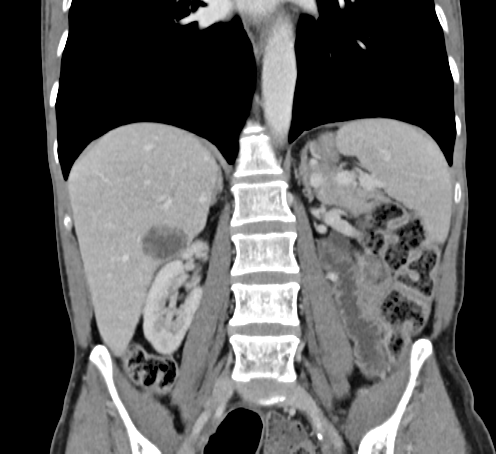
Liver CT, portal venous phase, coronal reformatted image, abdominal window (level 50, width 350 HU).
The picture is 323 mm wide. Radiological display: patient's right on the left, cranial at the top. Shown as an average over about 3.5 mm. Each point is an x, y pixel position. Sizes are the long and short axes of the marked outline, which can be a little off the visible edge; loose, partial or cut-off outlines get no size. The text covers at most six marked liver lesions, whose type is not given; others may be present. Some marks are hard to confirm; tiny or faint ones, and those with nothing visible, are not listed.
This plane shows a hypoattenuating mass lesion in the right hepatic lobe, about 30 x 25 mm. It is hypoattenuating to the liver parenchyma by about 80 HU (30 versus 110 HU).